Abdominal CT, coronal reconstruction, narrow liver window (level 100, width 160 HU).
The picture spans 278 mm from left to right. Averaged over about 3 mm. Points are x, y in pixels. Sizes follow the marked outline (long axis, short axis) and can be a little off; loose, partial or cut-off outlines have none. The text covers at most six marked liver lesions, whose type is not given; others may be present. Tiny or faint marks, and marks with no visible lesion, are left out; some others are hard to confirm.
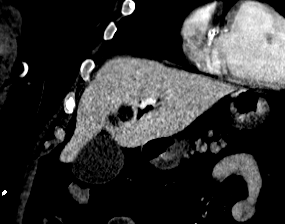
On this image: Hypoattenuating lesion in the right lobe, about 25 by 16 mm.
IMPRESSION: Hypoattenuating lesion in the right lobe, up to 2.5 cm here.